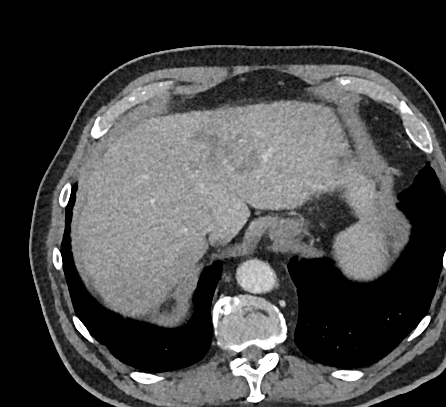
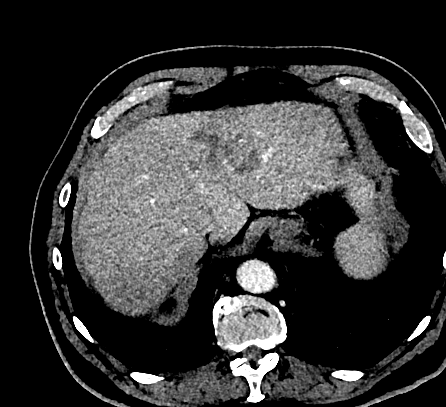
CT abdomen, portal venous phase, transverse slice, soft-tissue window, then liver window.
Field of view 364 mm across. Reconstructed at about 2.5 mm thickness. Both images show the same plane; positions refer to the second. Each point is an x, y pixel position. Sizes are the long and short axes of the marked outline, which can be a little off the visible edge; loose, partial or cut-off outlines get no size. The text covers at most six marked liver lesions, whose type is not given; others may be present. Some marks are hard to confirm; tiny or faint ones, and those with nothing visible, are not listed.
This slice shows a large slightly hypoattenuating mass in the left lobe. It measures about 70 HU against about 85 HU in the liver around it. Its outline is notched, as when neighboring lesions touch. It lies at (220, 147).